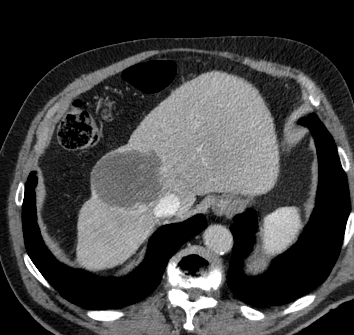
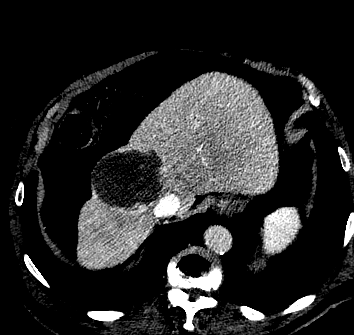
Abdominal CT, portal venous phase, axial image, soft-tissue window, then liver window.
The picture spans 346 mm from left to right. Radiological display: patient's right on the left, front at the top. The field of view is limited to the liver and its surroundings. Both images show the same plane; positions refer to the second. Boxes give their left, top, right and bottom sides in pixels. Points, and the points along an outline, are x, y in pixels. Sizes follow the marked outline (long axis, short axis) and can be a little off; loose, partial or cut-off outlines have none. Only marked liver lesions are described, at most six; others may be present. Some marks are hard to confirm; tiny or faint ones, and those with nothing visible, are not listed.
FINDINGS: This slice shows a hypoattenuating lesion in the liver, subcapsular, about 72 x 57 mm. Its attenuation is about 20 HU; the adjacent liver is about 95 HU. Its outline runs through (132, 150) (140, 152) (143, 154) (147, 154) (152, 151) (161, 160) (161, 165) (159, 168) (161, 189) (159, 192) (159, 196) (157, 200) (151, 203) (136, 204) (130, 207) (111, 206) (102, 201) (95, 193) (92, 184) (92, 172) (95, 166) (104, 157) (113, 153) (122, 153).
Summary: Hypoattenuating lesion, 7.2 cm, in the liver.